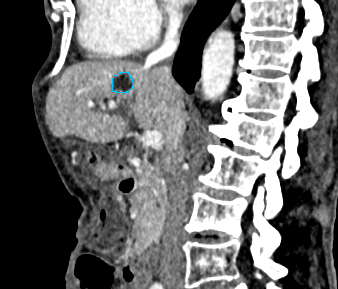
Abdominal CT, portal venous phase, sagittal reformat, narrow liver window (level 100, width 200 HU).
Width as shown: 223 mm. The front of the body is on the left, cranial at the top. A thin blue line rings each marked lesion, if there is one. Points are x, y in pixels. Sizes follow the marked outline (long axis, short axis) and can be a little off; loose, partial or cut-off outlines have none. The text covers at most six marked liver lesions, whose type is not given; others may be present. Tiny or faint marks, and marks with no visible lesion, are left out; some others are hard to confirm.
There is a round hypoattenuating focal lesion in the left lobe, measuring about 1.5 x 1.3 cm. It measures about 35 HU against about 120 HU in the liver around it. It is well defined.